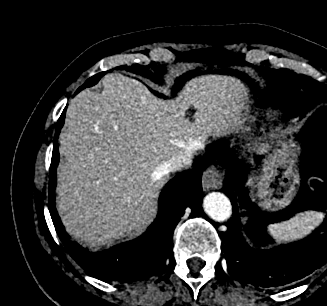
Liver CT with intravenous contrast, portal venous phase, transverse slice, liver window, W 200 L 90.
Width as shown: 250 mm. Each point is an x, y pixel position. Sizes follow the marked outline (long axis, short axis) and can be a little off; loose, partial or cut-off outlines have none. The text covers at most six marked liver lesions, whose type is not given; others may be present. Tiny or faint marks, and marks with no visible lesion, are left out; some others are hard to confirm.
- Findings: An ovoid hypoattenuating lesion is seen in the left liver lobe; it measures about 12 by 9 mm on this slice.
- Appearance: Its attenuation is about 25 HU; the adjacent liver is about 110 HU. It is well circumscribed.
- Position: (191, 112).
- Impression: Ovoid hypoattenuating lesion, 1.2 cm, in the left liver lobe.